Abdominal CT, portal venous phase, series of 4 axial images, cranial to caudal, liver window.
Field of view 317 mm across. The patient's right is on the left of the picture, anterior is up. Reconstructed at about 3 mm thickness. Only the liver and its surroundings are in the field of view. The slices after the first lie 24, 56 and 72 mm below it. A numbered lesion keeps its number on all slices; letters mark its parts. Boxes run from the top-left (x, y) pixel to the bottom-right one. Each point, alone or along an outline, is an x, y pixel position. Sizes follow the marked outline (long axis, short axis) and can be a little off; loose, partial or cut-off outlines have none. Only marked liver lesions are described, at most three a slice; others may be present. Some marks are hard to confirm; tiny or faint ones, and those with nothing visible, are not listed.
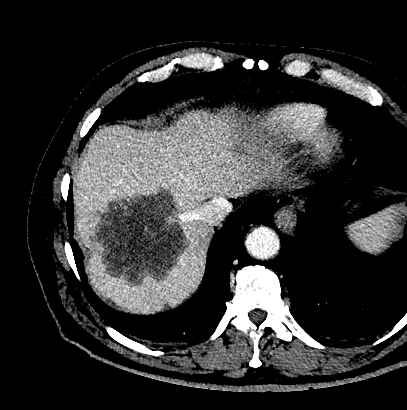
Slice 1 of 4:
(1) There is a hypoattenuating lesion in the right hepatic lobe, measuring about 80 x 69 mm. It is hypoattenuating to the liver parenchyma by about 65 HU (30 versus 95 HU). Location on the image: (95, 189) to (184, 284).
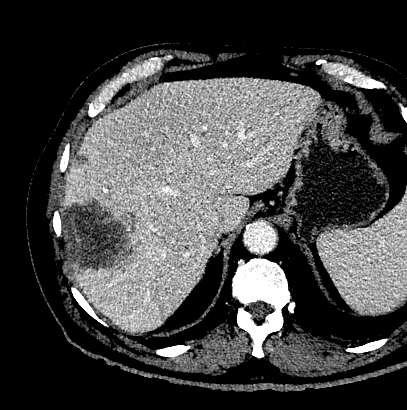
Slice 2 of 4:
This slice shows two marked liver lesions. (1) 62 x 46 mm ovoid hypoattenuating, poorly enhancing lesion in the right lobe, within (63, 201) to (131, 268). (2) Ovoid hypoattenuating, poorly enhancing lesion in the right liver lobe, at (80, 159). It is larger on the slices below. Lesion 1 measures about 35 HU against about 90 HU in the liver around it.
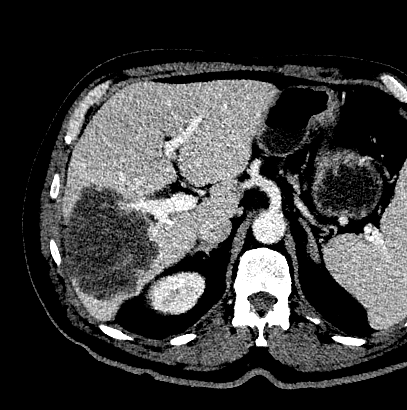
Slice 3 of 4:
(1) There is a hypoattenuating mass lesion in the right hepatic lobe, measuring about 90 x 74 mm. It measures about 30 HU against about 95 HU in the liver around it. It lies within (61, 185) to (157, 299).
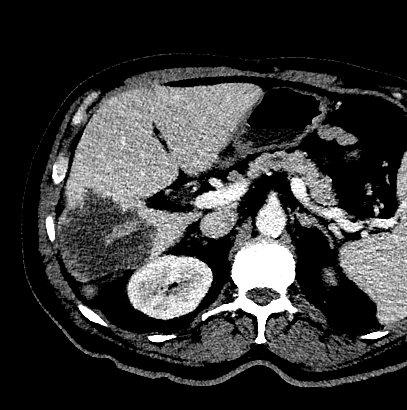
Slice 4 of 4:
(1) Rounded hypoattenuating lesion in the right lobe, subcapsular, about 77 x 70 mm. Its attenuation is about 30 HU; the adjacent liver is about 100 HU. Position: (58, 190) to (156, 279).
Conclusion: These slices show two marked liver lesions in the right lobe. The largest has a longest axial diameter of 90 mm over all slices, spans 132 mm from top to bottom and holds about 390 mL.